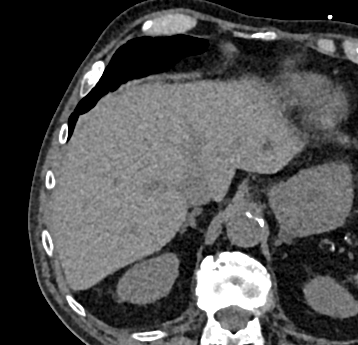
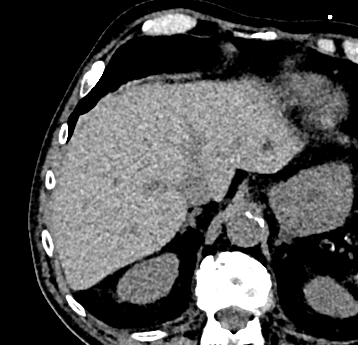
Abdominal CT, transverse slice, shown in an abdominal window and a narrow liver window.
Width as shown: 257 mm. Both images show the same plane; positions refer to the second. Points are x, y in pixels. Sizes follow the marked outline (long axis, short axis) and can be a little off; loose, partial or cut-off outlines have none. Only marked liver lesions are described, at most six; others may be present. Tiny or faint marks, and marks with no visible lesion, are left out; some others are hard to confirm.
Description: A hypoattenuating lesion is seen in the left lobe; it measures about 10 x 9 mm on this slice. It is hypoattenuating to the liver parenchyma by about 50 HU (10 versus 60 HU). Position: (266, 144).
Summary: Hypoattenuating lesion, 1.0 cm, in the left lobe.